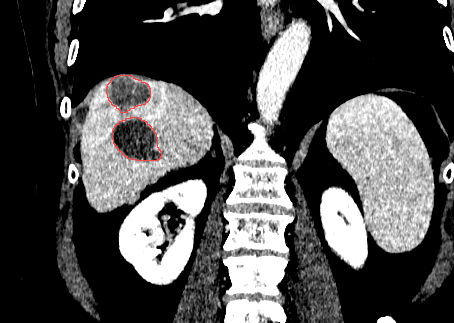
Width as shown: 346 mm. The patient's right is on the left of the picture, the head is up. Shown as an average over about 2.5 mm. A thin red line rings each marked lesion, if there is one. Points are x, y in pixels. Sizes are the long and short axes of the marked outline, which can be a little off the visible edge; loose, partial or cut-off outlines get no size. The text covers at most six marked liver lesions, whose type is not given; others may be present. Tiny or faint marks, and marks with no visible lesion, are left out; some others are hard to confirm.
CT of the upper abdomen, portal venous phase, coronal reformat, narrow liver window (level 80, width 150 HU).
Two focal liver lesions are marked on this plane. (1) 4.1 x 2.9 cm hypoattenuating mass in the right lobe, at (136, 139). (2) 3.3 x 2.8 cm rounded hypoattenuating, poorly enhancing lesion in the right lobe, subcapsular, at (124, 92). Lesion 1's attenuation is about 30 HU; the adjacent liver is about 115 HU. It is well circumscribed.